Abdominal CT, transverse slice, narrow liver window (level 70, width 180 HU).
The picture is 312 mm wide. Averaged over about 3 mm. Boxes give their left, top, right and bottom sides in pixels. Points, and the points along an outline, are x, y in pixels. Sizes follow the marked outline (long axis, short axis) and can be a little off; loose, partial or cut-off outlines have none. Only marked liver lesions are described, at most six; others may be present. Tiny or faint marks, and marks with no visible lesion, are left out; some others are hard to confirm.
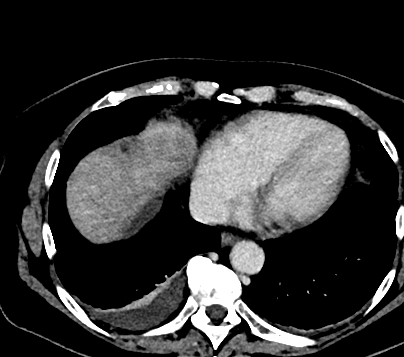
There is a lobulated heterogeneous mass in the liver. It is larger on the slices below. It could be a cluster of lesions or two adjacent lesions that have merged. Position: (178, 154).